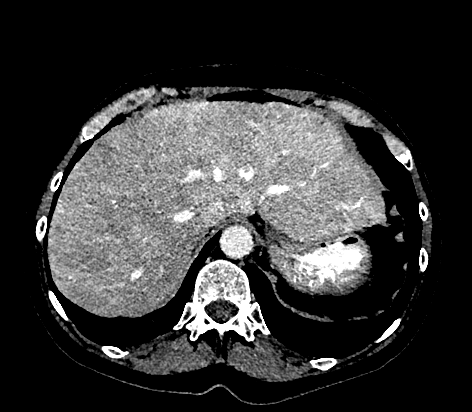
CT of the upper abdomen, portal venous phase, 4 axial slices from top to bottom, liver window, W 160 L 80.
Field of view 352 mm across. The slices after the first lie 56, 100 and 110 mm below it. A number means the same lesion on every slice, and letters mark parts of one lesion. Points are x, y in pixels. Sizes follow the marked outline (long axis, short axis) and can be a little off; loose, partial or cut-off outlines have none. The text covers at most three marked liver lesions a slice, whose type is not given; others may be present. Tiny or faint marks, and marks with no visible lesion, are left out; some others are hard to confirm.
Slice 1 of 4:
(1) Hypoattenuating lesion in the liver. Its attenuation is about 85 HU; the adjacent liver is about 105 HU. Position: (231, 198).
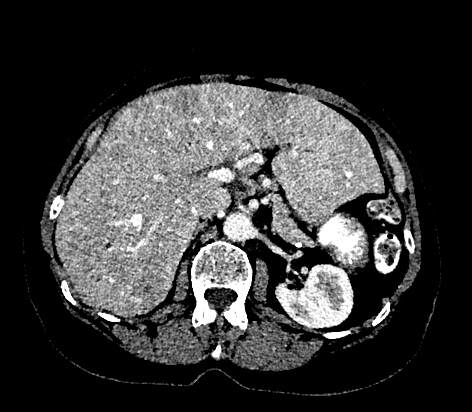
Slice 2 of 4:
This slice shows at least three marked liver lesions. (2) Heterogeneously enhancing lesion in the right lobe, posteriorly, at (150, 285). (3) 2.5 x 2.3 cm mildly hypoattenuating lesion in the left lobe, at (186, 102). (4) 0.3 cm hypoattenuating focal lesion in the right liver lobe, at (107, 246). At this size, lesion 4 is too small to characterize.
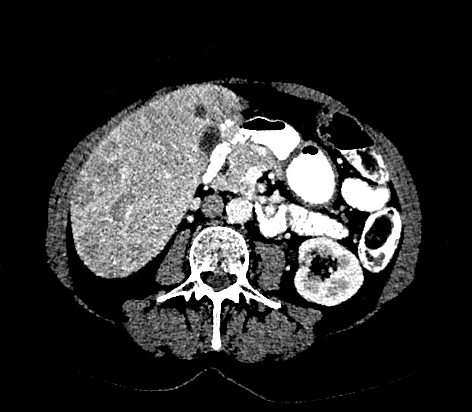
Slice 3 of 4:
At least three marked liver lesions are seen on this slice. (5) 1.8 x 1.8 cm rounded hypoattenuating focal lesion in the right lobe, at (82, 194). (6) Hypoattenuating lesion, 2.1 x 1.3 cm, in the right hepatic lobe, at (119, 209). (7) Round hypoattenuating lesion, 1.1 x 0.9 cm, in the left liver lobe, at (200, 111). Lesion 5 is hypoattenuating to the liver parenchyma by about 20 HU (85 versus 105 HU).
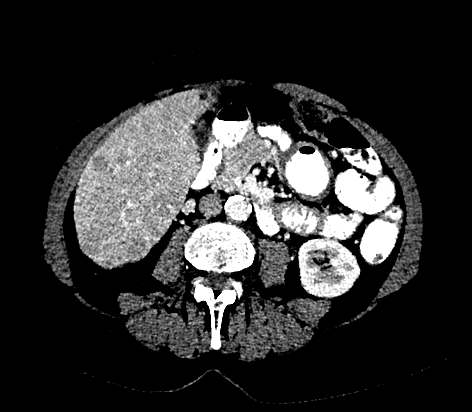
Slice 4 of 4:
At least three marked liver lesions are seen on this slice. (2) Hypoattenuating focal lesion in the right liver lobe, at (134, 247). This slice passes near its lower end. (8) Slightly hypoattenuating lesion, in the right hepatic lobe, at (100, 163). This slice passes near its lower end. (9) Hypoattenuating lesion, 0.4 cm, in the left hepatic lobe, at (202, 96). Lesion 9 is too small to characterize. Lesion 2 is hypoattenuating to the liver parenchyma by about 20 HU (85 versus 105 HU).
Conclusion: More than 15 liver lesions are marked in the scan in both lobes.